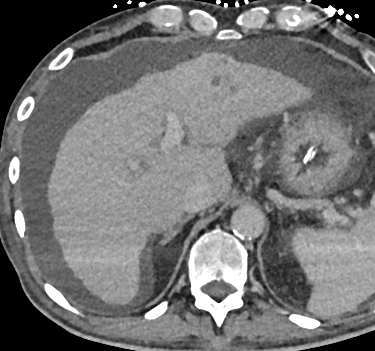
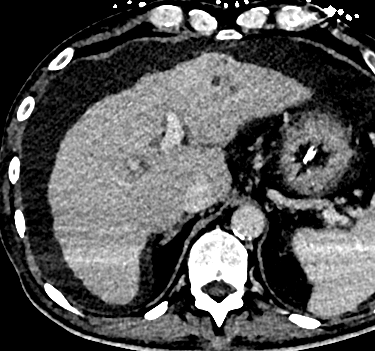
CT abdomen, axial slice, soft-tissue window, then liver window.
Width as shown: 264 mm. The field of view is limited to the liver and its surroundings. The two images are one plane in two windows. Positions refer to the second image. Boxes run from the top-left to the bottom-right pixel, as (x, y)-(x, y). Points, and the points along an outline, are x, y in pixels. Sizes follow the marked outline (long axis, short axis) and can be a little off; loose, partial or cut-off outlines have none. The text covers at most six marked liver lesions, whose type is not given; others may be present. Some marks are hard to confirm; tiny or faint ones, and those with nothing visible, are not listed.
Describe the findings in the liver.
Two marked liver lesions are seen on this slice. (1) 0.7 cm hypoattenuating focal lesion in the left lobe, within (211, 76)-(220, 85). (2) Hypoattenuating lesion, 0.5 cm, in the left hepatic lobe, within (230, 86)-(236, 92). Both are too small to characterize.